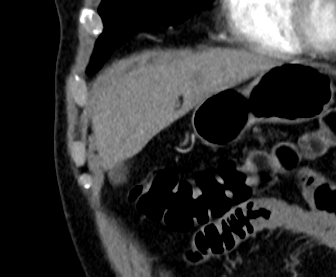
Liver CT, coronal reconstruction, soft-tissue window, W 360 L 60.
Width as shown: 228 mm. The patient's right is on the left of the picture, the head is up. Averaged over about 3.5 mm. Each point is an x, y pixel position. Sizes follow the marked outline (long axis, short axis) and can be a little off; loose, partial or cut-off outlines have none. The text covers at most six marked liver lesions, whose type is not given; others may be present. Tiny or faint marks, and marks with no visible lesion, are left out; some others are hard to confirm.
FINDINGS: This plane shows a hypoattenuating lesion in the liver, about 9 by 7 mm. At this size it is too small to characterize. Position: (198, 78).
Summary: Hypoattenuating lesion, 9 mm, in the liver.